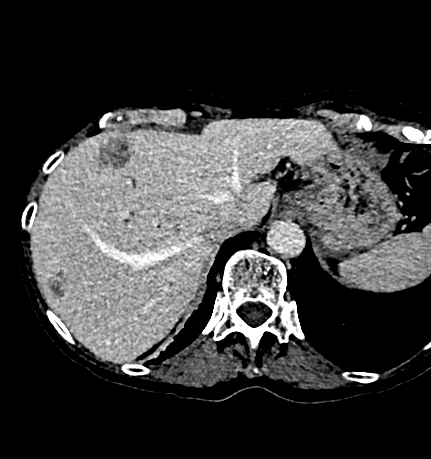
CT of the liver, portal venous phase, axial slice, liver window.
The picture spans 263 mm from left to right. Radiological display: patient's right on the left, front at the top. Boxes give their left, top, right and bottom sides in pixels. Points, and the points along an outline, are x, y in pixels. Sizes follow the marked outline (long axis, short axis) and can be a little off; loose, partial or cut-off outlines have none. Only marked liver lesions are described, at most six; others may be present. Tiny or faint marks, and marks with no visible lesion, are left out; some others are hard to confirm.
{"findings": "Two marked liver lesions are seen on this slice. (1) 22 by 19 mm hypoattenuating focal lesion in the right lobe, outline (110, 139) (124, 139) (130, 145) (131, 156) (123, 167) (115, 168) (104, 166) (99, 161) (100, 148). (2) Poorly enhancing, hypoattenuating lesion in the right hepatic lobe, at (57, 289).", "appearance": "Lesion 1's attenuation is about 70 HU; the adjacent liver is about 105 HU.", "impression": "Two liver lesions in the right lobe, the largest 2.2 cm on this slice."}